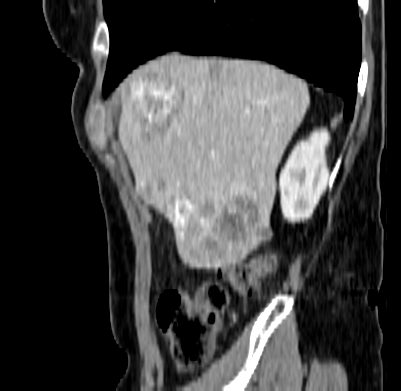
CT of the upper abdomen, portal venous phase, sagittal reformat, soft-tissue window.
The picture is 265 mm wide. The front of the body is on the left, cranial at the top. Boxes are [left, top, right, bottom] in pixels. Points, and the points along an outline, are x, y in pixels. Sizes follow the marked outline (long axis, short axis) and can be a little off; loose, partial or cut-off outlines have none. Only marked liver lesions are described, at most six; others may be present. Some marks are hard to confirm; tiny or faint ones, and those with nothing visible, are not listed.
{"findings": "This plane shows four marked areas, which belong to two liver lesions. (1a) Large heterogeneously enhancing part in the right hepatic lobe, at (205, 237). (2a) 5.3 x 4.0 cm part with heterogeneous enhancement mostly in the right hepatic lobe, within [125, 64, 184, 140]. (1b) Hypoattenuating part, in the right liver lobe, at (149, 189). (2b) 1.3 x 0.9 cm hypoattenuating part in the right lobe, subcapsular, within [209, 59, 223, 76].", "appearance": "Part 1a's values run from about 50 to 170 HU. It may consist of adjoining lesions.", "impression": "Multiple liver lesions in the right lobe."}